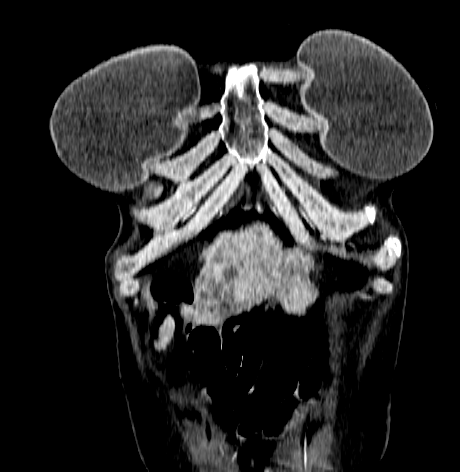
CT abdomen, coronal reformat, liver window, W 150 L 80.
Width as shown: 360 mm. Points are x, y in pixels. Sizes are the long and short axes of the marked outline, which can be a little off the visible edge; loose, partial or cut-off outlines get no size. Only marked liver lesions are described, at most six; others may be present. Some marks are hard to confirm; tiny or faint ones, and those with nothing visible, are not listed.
FINDINGS: This plane shows at least two marked liver lesions. (1) Hypoattenuating mass lesion mostly in the left hepatic lobe, at (222, 293). (2) Hypoattenuating lesion, in the left hepatic lobe, at (307, 274). Lesion 1 measures about 70 HU against about 100 HU in the liver around it. It could be a cluster of lesions or two adjacent lesions that have merged.
Impression: Multiple liver lesions in the left lobe.